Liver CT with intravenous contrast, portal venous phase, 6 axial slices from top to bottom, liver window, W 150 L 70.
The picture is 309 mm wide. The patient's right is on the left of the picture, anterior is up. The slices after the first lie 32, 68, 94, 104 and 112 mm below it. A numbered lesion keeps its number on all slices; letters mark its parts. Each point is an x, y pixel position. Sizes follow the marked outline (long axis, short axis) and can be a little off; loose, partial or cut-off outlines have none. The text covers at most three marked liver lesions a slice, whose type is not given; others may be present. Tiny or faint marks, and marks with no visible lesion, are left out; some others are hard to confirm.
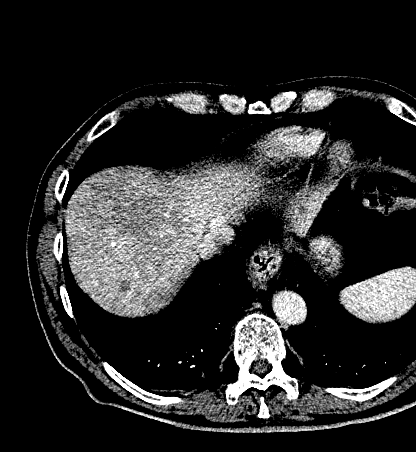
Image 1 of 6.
There are three marked areas on this slice; they are parts of two liver lesions. (1a) Faintly hypoattenuating part, mostly in the right hepatic lobe, at (141, 218). It is larger on the slices below. (1b) Hypoattenuating part in the right lobe, at (97, 189). This slice passes near its upper end. (2) Hypoattenuating focal lesion, 8 mm, in the right hepatic lobe, at (125, 285). Part 1a measures about 70 HU against about 85 HU in the liver around it.
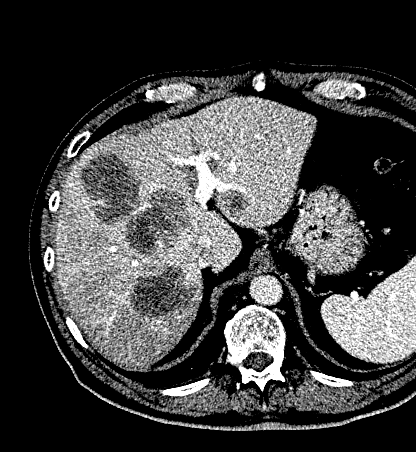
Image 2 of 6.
There are three marked areas on this slice; they are parts of two liver lesions. (1a) Lobulated poorly enhancing, hypoattenuating part, 89 x 52 mm overall, mostly in the right hepatic lobe, at (110, 183). (1b) Oval hypoattenuating, poorly enhancing part, 48 x 33 mm, in the right lobe, posteriorly, at (163, 293). (3) Poorly enhancing, hypoattenuating lesion, 20 x 18 mm, in the left lobe, at (234, 201). Part 1a's attenuation is about 50 HU; the adjacent liver is about 95 HU. It could be a cluster of lesions or two adjacent lesions that have merged.
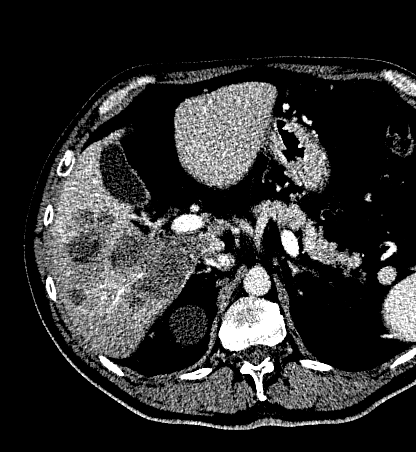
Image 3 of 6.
This slice shows two marked liver lesions. (1) Large poorly enhancing, hypoattenuating lesion, mostly in the right hepatic lobe, at (160, 269). (4) 13 x 11 mm hypoattenuating focal lesion in the right liver lobe, posteriorly, at (76, 296). Lesion 1's attenuation is about 50 HU; the adjacent liver is about 85 HU. It could be a cluster of lesions or two adjacent lesions that have merged.
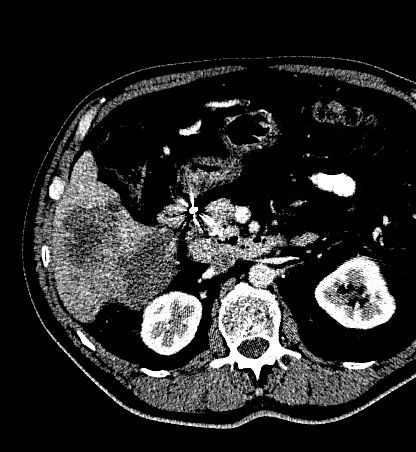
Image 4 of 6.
One marked liver lesion appears as two separate parts on this slice. (1a) Hypoattenuating, poorly enhancing part, 59 x 47 mm, in the right liver lobe, at (92, 233). (1b) Hypoattenuating, poorly enhancing part, 60 x 42 mm, in the right lobe, subcapsular, at (148, 269). Part 1a is hypoattenuating to the liver parenchyma by about 35 HU (45 versus 80 HU).
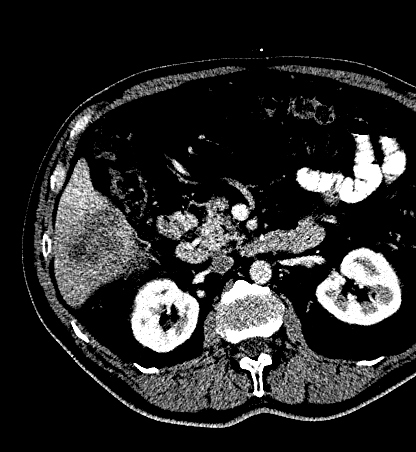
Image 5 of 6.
(1) Hypoattenuating lesion in the right hepatic lobe. It is larger on the slices above. It is hypoattenuating to the liver parenchyma by about 25 HU (50 versus 75 HU). Position: (98, 234).
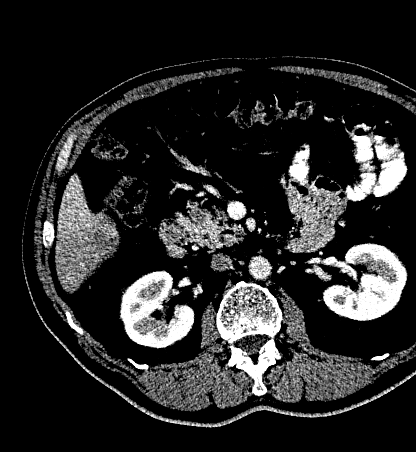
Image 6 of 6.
(1) Hypoattenuating focal lesion in the right liver lobe. This slice passes near its lower end. It measures about 55 HU against about 75 HU in the liver around it. It lies at (103, 239).
IMPRESSION: These slices show four marked liver lesions in both lobes.